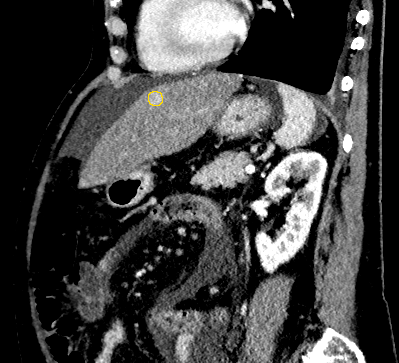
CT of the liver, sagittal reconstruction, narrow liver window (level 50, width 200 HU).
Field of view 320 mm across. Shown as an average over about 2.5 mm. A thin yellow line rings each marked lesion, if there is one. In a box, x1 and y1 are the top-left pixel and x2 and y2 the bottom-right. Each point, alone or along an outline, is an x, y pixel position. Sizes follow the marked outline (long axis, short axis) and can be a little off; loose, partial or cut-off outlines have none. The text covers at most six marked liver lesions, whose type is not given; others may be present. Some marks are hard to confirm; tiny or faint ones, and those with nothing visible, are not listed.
Description: There is a round hyperattenuating focal lesion in the left lobe, measuring about 1.1 x 1.0 cm. It measures about 100 HU against about 60 HU in the liver around it.
Impression: Round hyperattenuating focal lesion in the left lobe, up to 1.1 cm here.